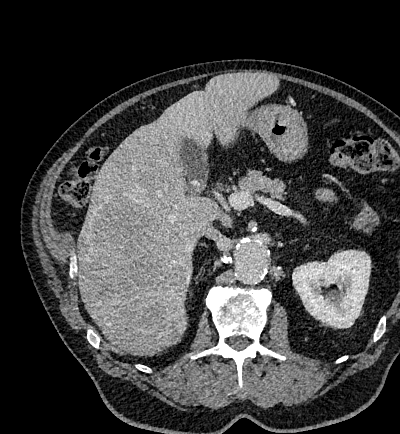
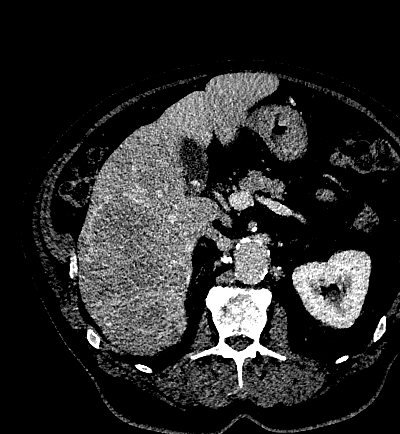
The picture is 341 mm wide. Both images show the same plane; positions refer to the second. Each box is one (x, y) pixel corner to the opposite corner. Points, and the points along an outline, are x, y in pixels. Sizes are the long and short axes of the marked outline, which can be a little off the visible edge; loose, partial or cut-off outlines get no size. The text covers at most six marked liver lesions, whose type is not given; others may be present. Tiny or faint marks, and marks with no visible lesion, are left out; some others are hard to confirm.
CT of the upper abdomen with intravenous contrast, portal venous phase, axial image, soft-tissue window, then liver window.
On this image: This slice shows two marked areas that join into one lesion outside it. (1a) Large slightly hypoattenuating part mainly in the right lobe, abutting the liver capsule, at (128, 297). (1b) Hypoattenuating part in the right liver lobe, at (83, 244). Part 1a measures about 80 HU against about 90 HU in the liver around it.